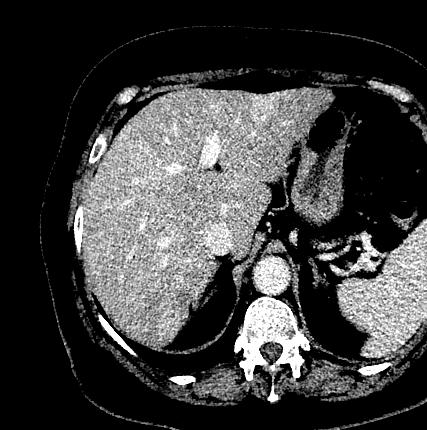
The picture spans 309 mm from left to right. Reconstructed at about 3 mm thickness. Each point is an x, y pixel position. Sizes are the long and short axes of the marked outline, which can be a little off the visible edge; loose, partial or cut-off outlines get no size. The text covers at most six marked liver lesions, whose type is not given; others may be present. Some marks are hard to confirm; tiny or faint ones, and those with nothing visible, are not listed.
CT abdomen, portal venous phase, axial image, narrow liver window (level 50, width 150 HU).
- Findings: Hypoattenuating lesion in the right lobe, posteriorly.
- Appearance: It measures about 50 HU against about 70 HU in the liver around it.
- Position: It lies at (184, 299).
- Impression: Hypoattenuating lesion in the right lobe on this slice.